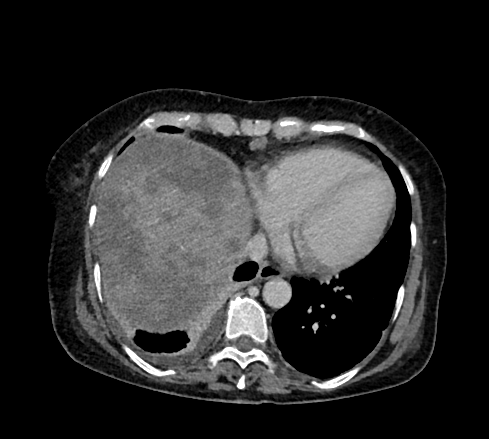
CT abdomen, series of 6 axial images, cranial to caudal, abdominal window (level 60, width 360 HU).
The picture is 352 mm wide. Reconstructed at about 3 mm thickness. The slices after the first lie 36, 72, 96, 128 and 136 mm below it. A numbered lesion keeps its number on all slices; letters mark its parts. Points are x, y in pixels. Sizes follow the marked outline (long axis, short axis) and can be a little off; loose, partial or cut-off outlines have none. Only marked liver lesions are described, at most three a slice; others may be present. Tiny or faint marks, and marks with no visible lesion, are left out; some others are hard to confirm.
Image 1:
This slice shows three marked areas that join into one lesion outside it. (1a) Large hypoattenuating part, mostly in the right hepatic lobe, at (176, 286). (1b) Large lobulated hypoattenuating part in the liver, at (196, 172). (1c) Hypoattenuating part in the liver, at (169, 217). Part 1a's attenuation is about 40 HU; the adjacent liver is about 65 HU. Its outline is notched, as when neighboring lesions touch.
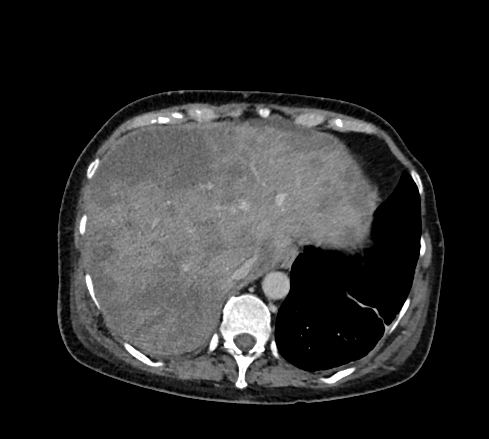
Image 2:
There are at least five marked areas on this slice; they are parts of at least three liver lesions. (1a) Large hypoattenuating part, mostly in the right hepatic lobe, at (164, 313). (1b) Large hypoattenuating part in the liver, at (176, 159). (1c) Large slightly hypoattenuating part in the liver, at (210, 242). Part 1a's attenuation is about 40 HU; the adjacent liver is about 60 HU. Its outline is notched, as when neighboring lesions touch.
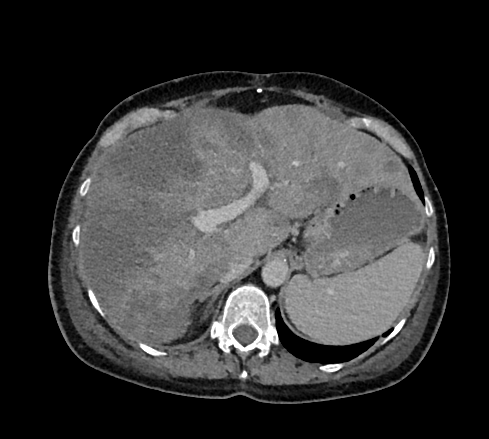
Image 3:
This slice shows at least five marked liver lesions. (1) Large hypoattenuating lesion, mainly in the right lobe, at (118, 244). (2) Hypoattenuating focal lesion in the left liver lobe, at (325, 190). (3) Lobulated hypoattenuating mass lesion in the left liver lobe, at (238, 135). Lesion 1's attenuation is about 30 HU; the adjacent liver is about 55 HU. It may consist of adjoining lesions.
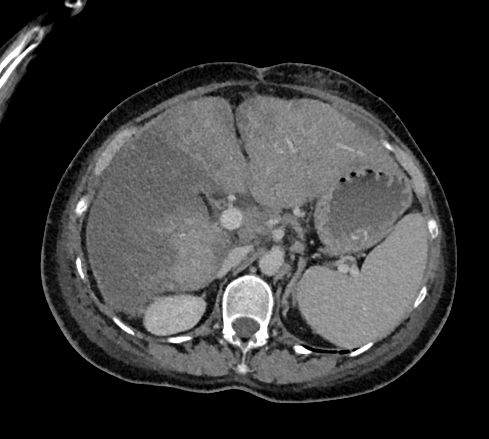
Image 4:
Two marked liver lesions are seen on this slice. (1) Hypoattenuating mass lesion, 13.3 x 6.9 cm, mainly in the right lobe, abutting the liver capsule, at (152, 179). (3) Hypoattenuating lesion, in the left lobe, at (269, 117). It is larger on the slices above. Lesion 1 is hypoattenuating to the liver parenchyma by about 30 HU (25 versus 55 HU).
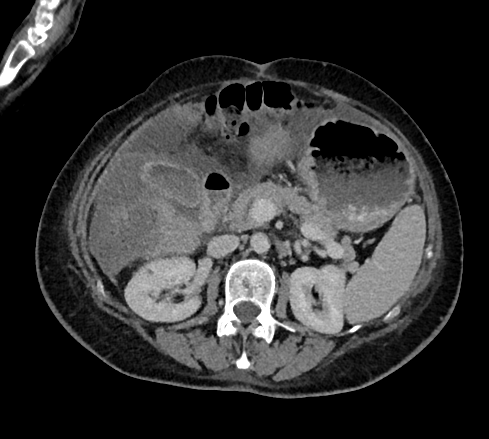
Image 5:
(1) This slice shows a large hypoattenuating lesion in the right hepatic lobe. It is larger on the slices above. It is hypoattenuating to the liver parenchyma by about 20 HU (30 versus 50 HU). Location on the image: (126, 226).
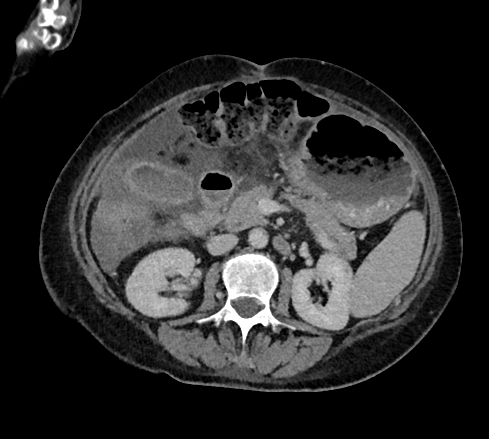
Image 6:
(1) Almost isoattenuating mass lesion in the right lobe, subcapsular. This slice passes near its lower end. Its attenuation is about 40 HU; the adjacent liver is about 45 HU. It may consist of adjoining lesions. It lies at (126, 233).
IMPRESSION: Six marked liver lesions are seen on these slices in both lobes.